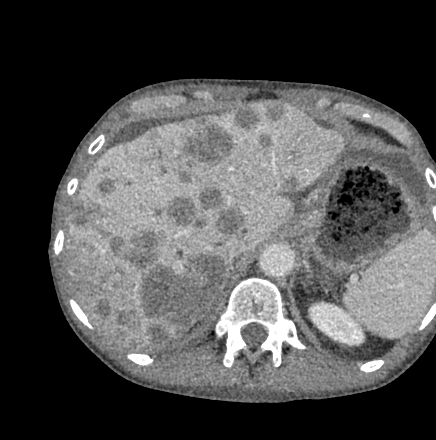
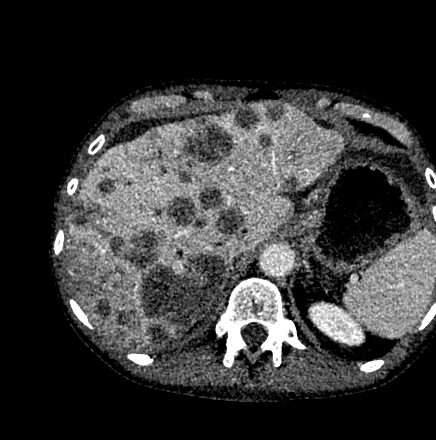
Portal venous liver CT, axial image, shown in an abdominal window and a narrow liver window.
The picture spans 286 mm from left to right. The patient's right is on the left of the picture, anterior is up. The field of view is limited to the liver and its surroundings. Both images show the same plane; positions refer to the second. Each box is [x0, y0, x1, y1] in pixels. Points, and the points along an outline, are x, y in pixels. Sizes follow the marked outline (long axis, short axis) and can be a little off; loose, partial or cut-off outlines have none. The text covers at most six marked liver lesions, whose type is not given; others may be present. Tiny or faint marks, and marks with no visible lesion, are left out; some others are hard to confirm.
{"findings": "This slice shows at least nine marked areas, which belong to at least three liver lesions. (1a) Large hypoattenuating part, mainly in the right lobe, at (172, 301). (1b) Lobulated hypoattenuating part in the liver, 5.2 x 2.8 cm overall, outline 205,188 216,189 226,207 233,207 241,212 244,223 237,233 228,235 221,232 217,228 211,213 205,226 200,229 174,224 168,218 166,210 175,198 186,198 197,202 200,193. (1c) Lobulated hypoattenuating part, in the liver, at (207, 143). (2a) Lobulated hypoattenuating, poorly enhancing part, 3.3 x 1.5 cm overall, in the left hepatic lobe, outline 272,104 279,104 283,108 283,114 277,120 271,120 263,115 260,121 251,128 243,128 236,124 234,120 236,112 241,108 248,106 253,107 263,114 266,108. (1d) Hypoattenuating part in the right hepatic lobe, at (84, 215). (1e) Round hypoattenuating, poorly enhancing part, 1.3 x 1.1 cm, in the right liver lobe, posteriorly, outline 101,299 107,300 112,307 112,314 108,317 102,317 96,312 97,303.", "appearance": "Part 1a's attenuation is about 55 HU; the adjacent liver is about 110 HU. It enhances only in part, measuring from about 30 to 105 HU. Its outline is notched, as when neighboring lesions touch.", "impression": "Multiple liver lesions in both lobes. All are hypoattenuating to the liver."}